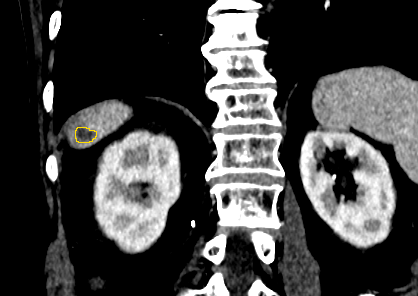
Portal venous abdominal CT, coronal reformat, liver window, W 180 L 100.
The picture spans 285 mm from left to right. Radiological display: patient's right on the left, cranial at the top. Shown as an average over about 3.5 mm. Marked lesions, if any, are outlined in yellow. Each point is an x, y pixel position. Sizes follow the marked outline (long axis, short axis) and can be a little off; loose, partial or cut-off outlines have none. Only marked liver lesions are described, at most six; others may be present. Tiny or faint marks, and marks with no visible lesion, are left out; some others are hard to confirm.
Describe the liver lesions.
There is an ovoid hypoattenuating, poorly enhancing lesion in the right lobe, measuring about 14 x 10 mm.
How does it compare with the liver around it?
It is hypoattenuating to the liver parenchyma by about 55 HU (55 versus 110 HU).